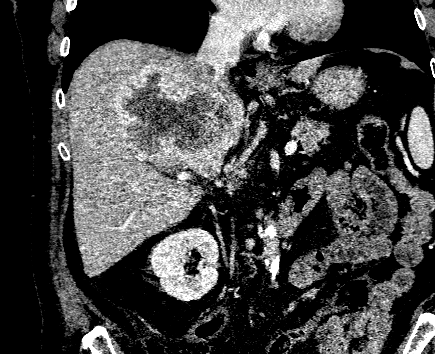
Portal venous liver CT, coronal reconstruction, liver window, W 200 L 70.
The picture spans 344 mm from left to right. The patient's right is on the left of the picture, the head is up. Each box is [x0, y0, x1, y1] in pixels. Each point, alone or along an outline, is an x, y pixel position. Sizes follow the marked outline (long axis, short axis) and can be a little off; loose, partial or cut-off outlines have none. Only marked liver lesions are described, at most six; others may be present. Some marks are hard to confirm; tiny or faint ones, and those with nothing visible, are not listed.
On this image: There is a large lobulated hypoattenuating mass lesion in the liver. It measures about 55 HU against about 95 HU in the liver around it. It enhances only in part, measuring from about 10 to 125 HU. It may consist of adjoining lesions. Position: (147, 101).
Summary: Large lobulated hypoattenuating mass lesion in the liver on this plane.